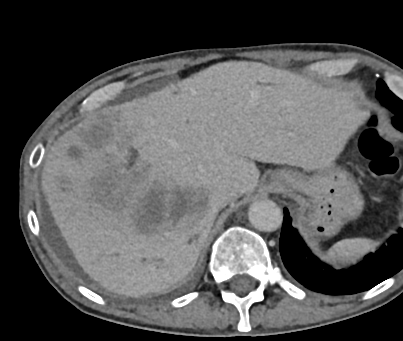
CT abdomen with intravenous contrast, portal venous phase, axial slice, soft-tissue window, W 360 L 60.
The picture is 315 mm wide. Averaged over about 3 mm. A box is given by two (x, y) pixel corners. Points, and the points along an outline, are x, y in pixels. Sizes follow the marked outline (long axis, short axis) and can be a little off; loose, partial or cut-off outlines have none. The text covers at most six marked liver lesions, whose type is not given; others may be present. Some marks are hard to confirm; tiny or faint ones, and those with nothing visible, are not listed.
Description: Poorly enhancing, hypoattenuating lesion mostly in the right hepatic lobe, about 11.8 x 4.6 cm overall. It measures about 55 HU against about 85 HU in the liver around it. Its outline is notched, as when neighboring lesions touch. It lies within (68, 110)-(208, 232).
Summary: Poorly enhancing, hypoattenuating lesion mostly in the right hepatic lobe, up to 11.8 cm here.